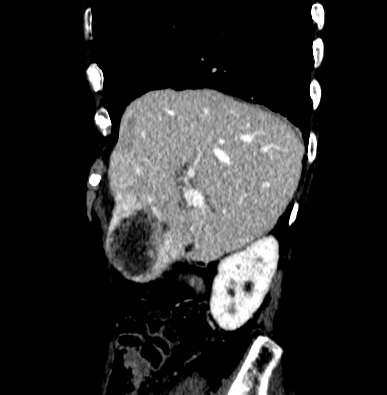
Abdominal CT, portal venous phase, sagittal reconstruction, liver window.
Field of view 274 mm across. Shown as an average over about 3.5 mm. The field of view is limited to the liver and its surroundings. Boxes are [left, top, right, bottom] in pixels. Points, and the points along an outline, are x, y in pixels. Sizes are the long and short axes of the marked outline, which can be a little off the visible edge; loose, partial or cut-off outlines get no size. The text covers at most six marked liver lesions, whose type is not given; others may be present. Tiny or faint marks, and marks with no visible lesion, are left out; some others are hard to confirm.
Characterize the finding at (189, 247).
Hypoattenuating focal lesion in the right lobe, about 5 mm. It is too small to characterize.
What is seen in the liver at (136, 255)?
Hypoattenuating lesion in the right hepatic lobe, anteriorly, about 48 by 36 mm. It measures about 55 HU against about 135 HU in the liver around it. It enhances only in part, measuring from about 30 to 105 HU.